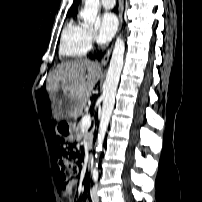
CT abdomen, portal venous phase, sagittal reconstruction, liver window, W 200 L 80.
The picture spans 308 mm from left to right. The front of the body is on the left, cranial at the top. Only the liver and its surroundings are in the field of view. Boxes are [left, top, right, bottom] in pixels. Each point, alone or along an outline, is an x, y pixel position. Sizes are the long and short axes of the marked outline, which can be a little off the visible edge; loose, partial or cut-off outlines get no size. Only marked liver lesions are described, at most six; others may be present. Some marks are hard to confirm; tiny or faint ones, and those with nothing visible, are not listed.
On this image: This plane shows a large lobulated hypoattenuating lesion in the left liver lobe, subcapsular. It measures about 65 HU against about 85 HU in the liver around it. Its outline is notched, as when neighboring lesions touch. Location on the image: (63, 105).
IMPRESSION: Large lobulated hypoattenuating lesion in the left liver lobe on this plane.